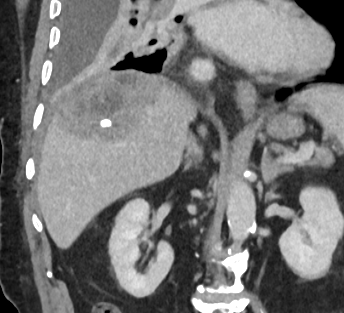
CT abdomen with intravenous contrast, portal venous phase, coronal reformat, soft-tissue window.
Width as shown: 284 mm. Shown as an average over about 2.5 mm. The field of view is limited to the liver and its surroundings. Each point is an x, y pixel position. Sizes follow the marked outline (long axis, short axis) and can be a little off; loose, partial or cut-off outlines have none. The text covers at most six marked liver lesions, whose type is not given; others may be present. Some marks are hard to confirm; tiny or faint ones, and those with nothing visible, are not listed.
- Findings: A hypoattenuating mass is seen in the right hepatic lobe, subcapsular; it measures about 9.5 x 5.8 cm on this plane.
- Appearance: Its attenuation is about 65 HU; the adjacent liver is about 105 HU. It is heterogeneous, ranging from about 25 to 85 HU. A markedly hyperattenuating focus of over 1000 HU lies within it.
- Impression: Hypoattenuating mass in the right hepatic lobe, 9.5 cm on this plane.